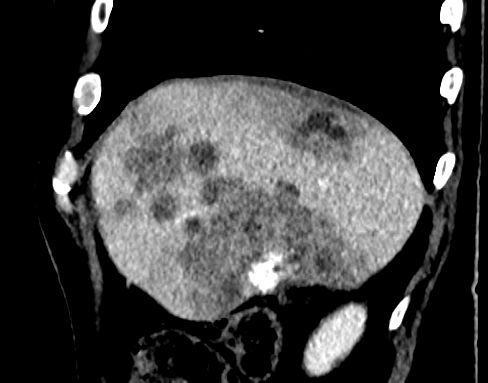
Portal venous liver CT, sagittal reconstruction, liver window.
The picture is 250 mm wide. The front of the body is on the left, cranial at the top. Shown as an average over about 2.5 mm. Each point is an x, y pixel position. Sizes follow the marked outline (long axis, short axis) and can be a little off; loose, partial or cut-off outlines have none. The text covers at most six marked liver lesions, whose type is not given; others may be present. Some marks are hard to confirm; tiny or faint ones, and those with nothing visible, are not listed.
On this image: At least three marked liver lesions are seen on this plane. (1) Large hypoattenuating lesion, in the right liver lobe, at (251, 230). (2) Hypoattenuating lesion, in the right liver lobe, subcapsular, at (320, 130). (3) Hypoattenuating focal lesion, in the right hepatic lobe, toward the front, at (123, 206). This plane passes near its edge. Lesion 1's attenuation is about 70 HU; the adjacent liver is about 105 HU. It is heterogeneous, ranging from about 45 to 95 HU. It may consist of adjoining lesions.
Impression: Multiple liver lesions in the right lobe. All are hypoattenuating to the liver.